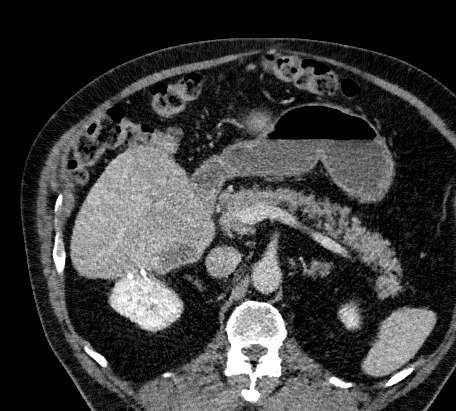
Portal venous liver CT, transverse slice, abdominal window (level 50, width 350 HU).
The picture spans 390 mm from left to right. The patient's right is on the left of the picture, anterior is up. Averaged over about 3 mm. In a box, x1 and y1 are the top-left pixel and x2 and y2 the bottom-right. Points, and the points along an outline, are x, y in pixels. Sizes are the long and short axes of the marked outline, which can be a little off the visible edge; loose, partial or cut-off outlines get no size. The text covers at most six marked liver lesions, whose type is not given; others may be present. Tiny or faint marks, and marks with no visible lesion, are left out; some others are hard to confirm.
FINDINGS: This slice shows a poorly enhancing, hypoattenuating mass mainly in the right lobe, subcapsular, about 34 by 20 mm. It is hypoattenuating to the liver parenchyma by about 50 HU (45 versus 95 HU). Its bounding box is x1=159 y1=242 x2=196 y2=270.
Conclusion: Poorly enhancing, hypoattenuating mass, 3.4 cm, mainly in the right lobe.